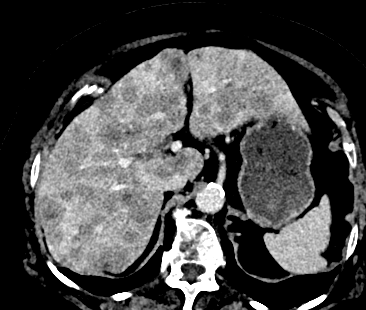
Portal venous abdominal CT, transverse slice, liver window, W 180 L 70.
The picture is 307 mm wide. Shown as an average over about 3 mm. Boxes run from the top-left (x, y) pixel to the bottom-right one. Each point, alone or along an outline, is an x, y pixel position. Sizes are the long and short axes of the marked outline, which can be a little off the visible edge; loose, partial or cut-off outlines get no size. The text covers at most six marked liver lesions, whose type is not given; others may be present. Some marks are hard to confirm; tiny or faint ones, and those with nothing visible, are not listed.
{"findings": "There are at least 11 marked areas on this slice; they are parts of at least six liver lesions. (1a) Large lobulated part with heterogeneous enhancement, in the left lobe, at (241, 86). (1b) Large hypoattenuating part in the liver, at (163, 108). (1c) Large hypoattenuating part, mostly in the right hepatic lobe, at (133, 210). (1d) Lobulated hypoattenuating part, 5.2 x 2.2 cm overall, in the right hepatic lobe, posteriorly, subcapsular, within (70, 247) to (130, 273). (2) 3.1 x 2.6 cm hypoattenuating mass in the left liver lobe, within (157, 51) to (187, 83). (3) Hypoattenuating lesion, 3.8 x 1.8 cm overall, in the right hepatic lobe, toward the back, within (42, 199) to (63, 242).", "appearance": "Part 1a may consist of adjoining lesions.", "impression": "Multiple liver lesions in both lobes."}